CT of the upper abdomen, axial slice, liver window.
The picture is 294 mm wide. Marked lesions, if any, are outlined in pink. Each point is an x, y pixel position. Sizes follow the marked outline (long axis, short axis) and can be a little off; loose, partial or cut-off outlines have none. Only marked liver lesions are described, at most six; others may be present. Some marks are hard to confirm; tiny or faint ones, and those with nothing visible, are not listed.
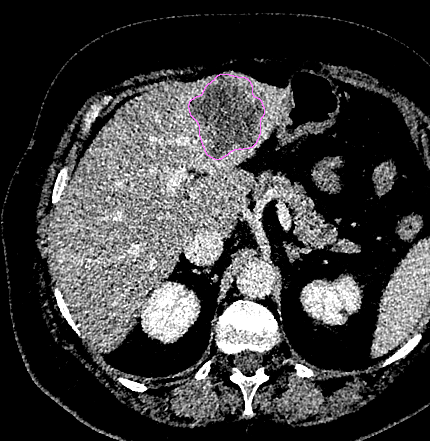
{"findings": "A hypoattenuating mass lesion is seen in the left hepatic lobe; it measures about 58 by 52 mm on this slice.", "appearance": "Its attenuation is about 30 HU; the adjacent liver is about 70 HU.", "impression": "Hypoattenuating mass lesion in the left hepatic lobe, 5.8 cm on this slice."}